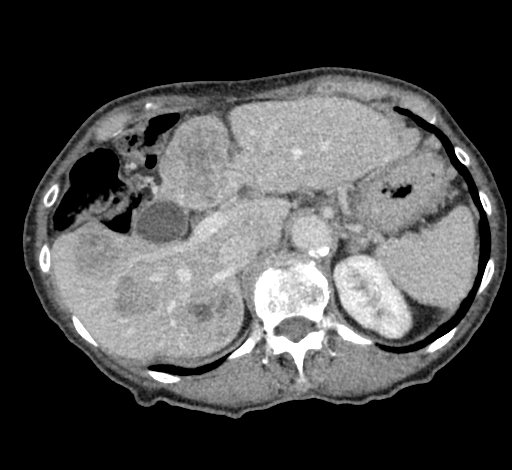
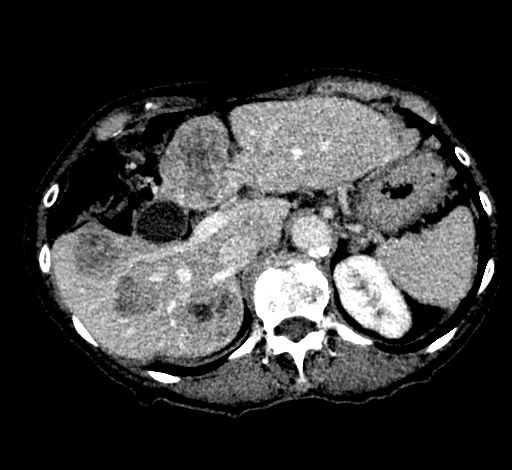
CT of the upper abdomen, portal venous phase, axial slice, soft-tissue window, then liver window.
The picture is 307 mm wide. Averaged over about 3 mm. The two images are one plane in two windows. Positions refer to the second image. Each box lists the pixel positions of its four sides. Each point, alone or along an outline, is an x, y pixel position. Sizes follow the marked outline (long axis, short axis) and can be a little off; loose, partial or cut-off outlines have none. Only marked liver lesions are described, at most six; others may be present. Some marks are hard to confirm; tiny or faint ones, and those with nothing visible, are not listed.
FINDINGS: This slice shows four marked areas, which belong to three liver lesions. (1) 49 x 35 mm ovoid hypoattenuating mass lesion in the liver, within left=169, top=119, right=227, bottom=199. (2) Hypoattenuating mass lesion mostly in the right hepatic lobe, at (217, 311). (3a) Rounded hypoattenuating part, 30 x 27 mm, in the right hepatic lobe, within left=74, top=229, right=117, bottom=275. (3b) 28 x 26 mm rounded hypoattenuating part in the right hepatic lobe, within left=115, top=276, right=156, bottom=316. Lesion 1 measures about 85 HU against about 110 HU in the liver around it.
IMPRESSION: Multiple liver lesions. All are hypoattenuating to the liver.